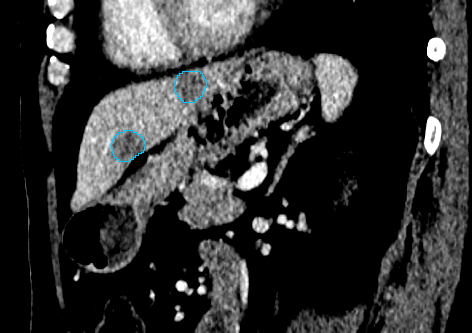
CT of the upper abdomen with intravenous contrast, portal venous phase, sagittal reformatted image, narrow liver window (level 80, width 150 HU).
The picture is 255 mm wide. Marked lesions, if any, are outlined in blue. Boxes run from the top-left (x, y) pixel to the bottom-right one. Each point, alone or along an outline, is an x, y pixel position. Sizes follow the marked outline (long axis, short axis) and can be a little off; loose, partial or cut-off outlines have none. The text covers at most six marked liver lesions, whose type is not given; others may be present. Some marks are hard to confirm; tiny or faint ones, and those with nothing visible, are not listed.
Description: This plane shows two marked liver lesions. (1) Round hypoattenuating lesion, 18 by 16 mm, in the left lobe, subcapsular, at (126, 145). (2) Round hypoattenuating lesion, 18 by 16 mm, in the left lobe, at (189, 85). Lesion 1 is hypoattenuating to the liver parenchyma by about 35 HU (65 versus 100 HU).
IMPRESSION: Two liver lesions in the left lobe, the largest 1.8 cm on this plane.